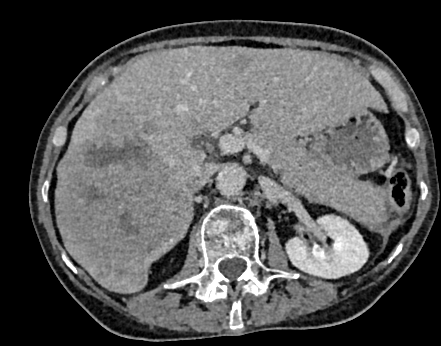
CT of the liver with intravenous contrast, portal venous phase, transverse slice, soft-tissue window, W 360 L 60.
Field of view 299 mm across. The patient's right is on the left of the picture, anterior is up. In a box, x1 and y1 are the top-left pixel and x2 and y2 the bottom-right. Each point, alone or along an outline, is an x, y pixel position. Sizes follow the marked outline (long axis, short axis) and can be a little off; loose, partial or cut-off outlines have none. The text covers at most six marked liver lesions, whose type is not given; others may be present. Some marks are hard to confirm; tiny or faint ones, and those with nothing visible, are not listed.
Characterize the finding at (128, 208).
Large hypoattenuating mass lesion mostly in the right hepatic lobe. Its attenuation is about 65 HU; the adjacent liver is about 90 HU. It enhances only in part, measuring from about 25 to 85 HU. Its outline is notched, as when neighboring lesions touch.
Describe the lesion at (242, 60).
Rounded hypoattenuating lesion in the left hepatic lobe, about 13 by 12 mm. Its attenuation is about 70 HU; the adjacent liver is about 90 HU.